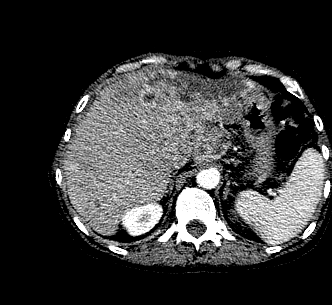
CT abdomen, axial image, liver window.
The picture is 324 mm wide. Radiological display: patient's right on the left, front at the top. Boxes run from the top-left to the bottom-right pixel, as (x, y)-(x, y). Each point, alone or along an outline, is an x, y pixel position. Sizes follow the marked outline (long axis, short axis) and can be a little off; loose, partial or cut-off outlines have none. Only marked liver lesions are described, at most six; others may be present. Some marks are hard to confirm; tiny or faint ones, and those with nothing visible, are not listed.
Findings: This slice shows at least two marked areas that join into one lesion outside it. (1a) Lobulated hypoattenuating part in the left liver lobe, 74 by 26 mm overall, outline (183, 75) (193, 77) (203, 82) (205, 80) (219, 80) (222, 78) (227, 80) (239, 79) (242, 83) (242, 86) (235, 94) (224, 99) (211, 100) (201, 95) (198, 95) (191, 101) (183, 101) (180, 99) (176, 90) (171, 87) (167, 81). (1b) Hypoattenuating part, 12 by 10 mm, in the liver, outline (149, 92) (154, 94) (154, 98) (151, 101) (145, 101) (143, 97) (146, 93). Part 1a measures about 50 HU against about 80 HU in the liver around it. It may consist of adjoining lesions.